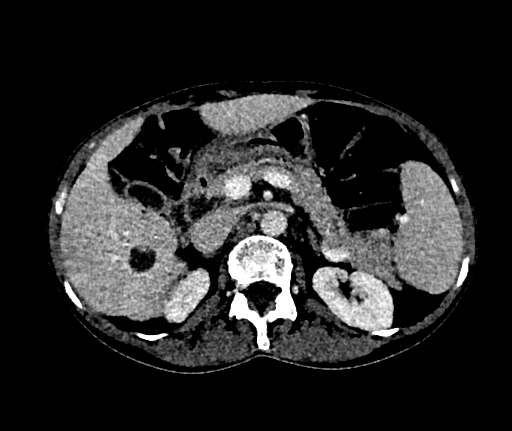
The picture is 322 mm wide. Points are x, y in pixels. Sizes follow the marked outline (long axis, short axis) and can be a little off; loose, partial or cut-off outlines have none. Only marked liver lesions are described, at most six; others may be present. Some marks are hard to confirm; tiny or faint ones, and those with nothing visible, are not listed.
Liver CT, portal venous phase, axial image, narrow liver window (level 100, width 160 HU).
{"findings": "This slice shows a rounded hypoattenuating lesion in the right lobe, about 1.7 x 1.6 cm.", "appearance": "It measures about 25 HU against about 115 HU in the liver around it. It is well circumscribed.", "impression": "Rounded hypoattenuating lesion in the right lobe, up to 1.7 cm here."}